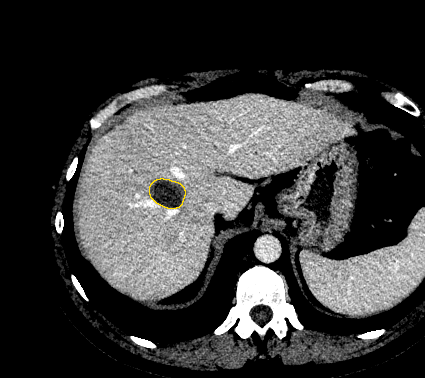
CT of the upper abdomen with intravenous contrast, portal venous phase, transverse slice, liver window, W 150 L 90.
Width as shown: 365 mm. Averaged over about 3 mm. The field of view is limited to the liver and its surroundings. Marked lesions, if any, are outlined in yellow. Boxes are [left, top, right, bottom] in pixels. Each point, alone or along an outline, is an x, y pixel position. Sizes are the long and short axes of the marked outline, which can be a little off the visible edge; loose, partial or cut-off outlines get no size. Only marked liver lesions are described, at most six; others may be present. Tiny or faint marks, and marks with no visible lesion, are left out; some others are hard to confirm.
On this image: This slice shows an ovoid hypoattenuating, poorly enhancing mass mainly in the right lobe, about 30 by 23 mm. It is hypoattenuating to the liver parenchyma by about 70 HU (40 versus 110 HU).
Conclusion: Ovoid hypoattenuating, poorly enhancing mass, 3.0 cm, mainly in the right lobe.